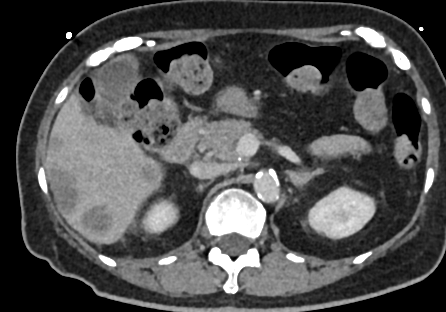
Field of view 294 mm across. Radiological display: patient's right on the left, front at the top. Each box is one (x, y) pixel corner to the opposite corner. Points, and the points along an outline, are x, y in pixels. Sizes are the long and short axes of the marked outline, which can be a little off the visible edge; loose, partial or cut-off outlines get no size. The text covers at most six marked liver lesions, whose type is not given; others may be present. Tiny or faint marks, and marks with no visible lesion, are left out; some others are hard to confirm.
Abdominal CT, portal venous phase, axial image, soft-tissue window, W 400 L 50.
FINDINGS: There are four marked areas on this slice; they are parts of three liver lesions. (1a) Poorly enhancing, hypoattenuating part, 33 x 16 mm, in the right lobe, within (48, 166) to (78, 213). (1b) 21 x 19 mm poorly enhancing, hypoattenuating part in the right hepatic lobe, toward the back, within (81, 206) to (111, 233). (2) 11 x 10 mm poorly enhancing, hypoattenuating focal lesion in the right hepatic lobe, within (142, 165) to (155, 180). (3) 7 mm hypoattenuating focal lesion in the right liver lobe, within (51, 138) to (60, 147). At this size, lesion 3 is too small to characterize. Part 1a is hypoattenuating to the liver parenchyma by about 50 HU (45 versus 95 HU).
IMPRESSION: Multiple liver lesions in the right lobe, up to 3.3 cm here. All are hypoattenuating to the liver.